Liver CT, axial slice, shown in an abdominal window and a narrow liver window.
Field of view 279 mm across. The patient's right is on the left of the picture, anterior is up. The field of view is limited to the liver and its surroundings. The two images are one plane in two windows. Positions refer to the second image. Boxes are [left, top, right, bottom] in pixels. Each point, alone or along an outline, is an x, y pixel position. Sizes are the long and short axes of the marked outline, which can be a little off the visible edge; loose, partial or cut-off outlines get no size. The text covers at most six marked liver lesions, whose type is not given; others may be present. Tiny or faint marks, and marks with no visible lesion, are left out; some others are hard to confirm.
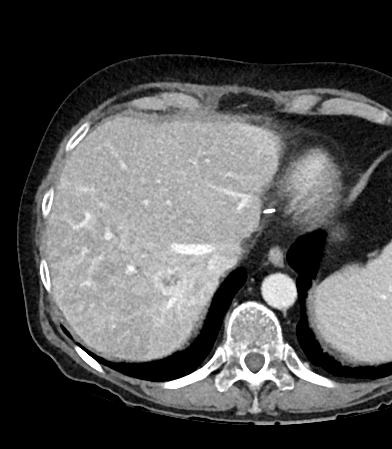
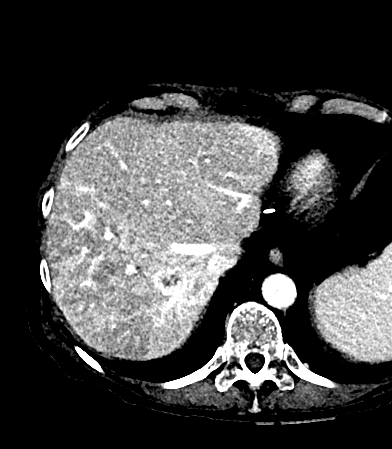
Description: This slice shows at least two marked liver lesions. (1) Hypoattenuating lesion, in the right hepatic lobe, at (103, 272). (2) Hypoattenuating focal lesion in the right hepatic lobe, at (168, 281). It is larger on the slices below. Lesion 1 measures about 100 HU against about 125 HU in the liver around it.
IMPRESSION: Multiple liver lesions in the right lobe.